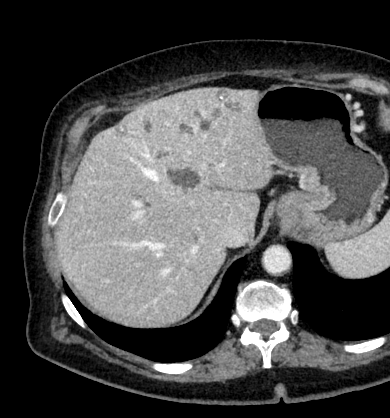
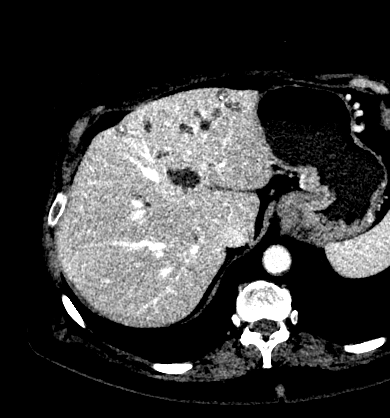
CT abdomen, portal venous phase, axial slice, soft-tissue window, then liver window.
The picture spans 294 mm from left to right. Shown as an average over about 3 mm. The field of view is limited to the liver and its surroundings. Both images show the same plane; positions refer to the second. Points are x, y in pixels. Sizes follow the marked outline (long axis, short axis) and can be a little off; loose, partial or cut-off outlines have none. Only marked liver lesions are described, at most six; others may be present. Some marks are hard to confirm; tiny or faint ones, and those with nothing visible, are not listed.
Description: Four marked liver lesions are seen on this slice. (1) 23 x 15 mm oval hypoattenuating lesion in the liver, at (185, 178). (2) Hypoattenuating lesion, 7 mm, in the liver, at (147, 126). (3) Hypoattenuating lesion, in the left hepatic lobe, at (216, 112). It is larger on the slices above. (4) Hypoattenuating lesion, in the liver, at (205, 126). Lesion 2 is too small to characterize. Lesion 1's attenuation is about 25 HU; the adjacent liver is about 115 HU. It is well defined.
Conclusion: Multiple liver lesions, up to 2.3 cm here. All are hypoattenuating to the liver.